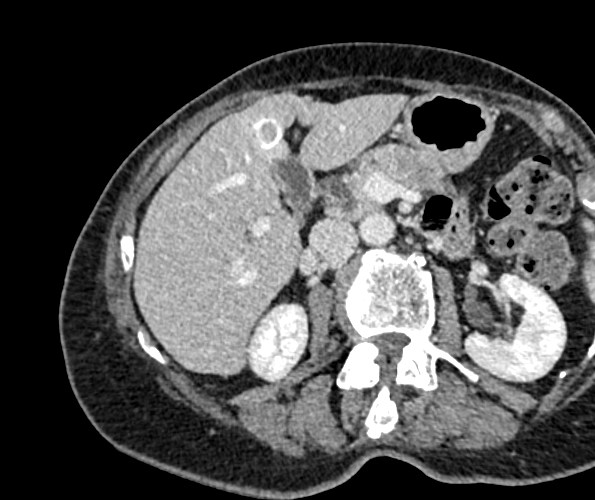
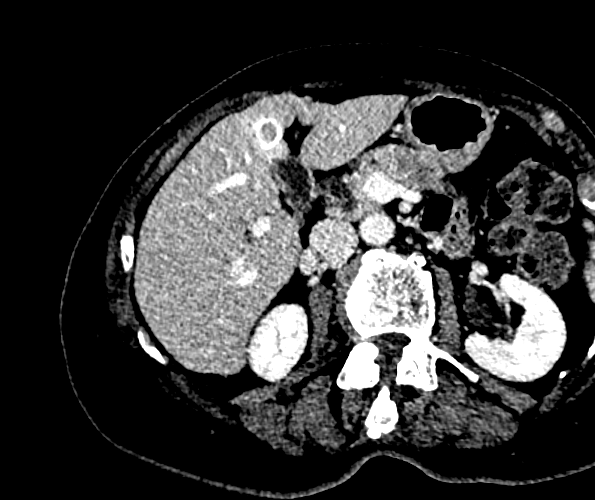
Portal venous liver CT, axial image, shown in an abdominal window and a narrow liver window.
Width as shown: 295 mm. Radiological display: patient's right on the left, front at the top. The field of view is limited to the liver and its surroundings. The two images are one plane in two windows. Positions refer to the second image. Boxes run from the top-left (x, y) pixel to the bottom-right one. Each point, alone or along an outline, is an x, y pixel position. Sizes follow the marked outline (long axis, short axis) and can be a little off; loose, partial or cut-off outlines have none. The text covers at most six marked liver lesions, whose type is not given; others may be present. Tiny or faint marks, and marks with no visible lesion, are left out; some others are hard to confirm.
On this image: Lesion in the liver. It lies at (266, 133).
Impression: Lesion in the liver.